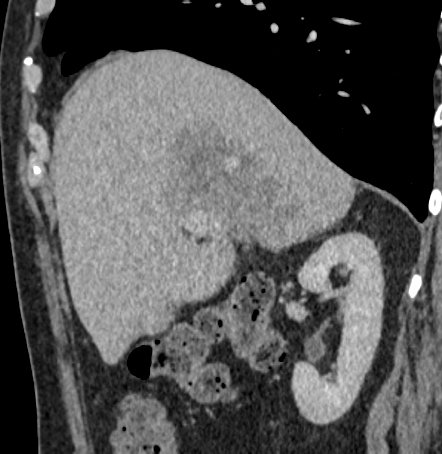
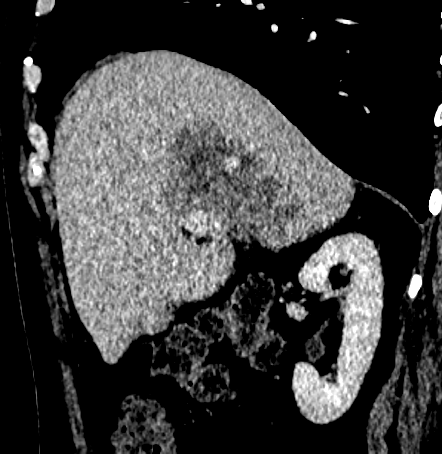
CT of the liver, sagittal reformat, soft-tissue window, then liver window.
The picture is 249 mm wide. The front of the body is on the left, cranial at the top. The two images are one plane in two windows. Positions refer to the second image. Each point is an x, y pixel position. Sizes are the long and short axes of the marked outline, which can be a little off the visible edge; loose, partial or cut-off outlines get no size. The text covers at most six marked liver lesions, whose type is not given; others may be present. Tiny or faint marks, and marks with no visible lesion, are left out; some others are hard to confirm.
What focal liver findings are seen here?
This plane shows a lobulated hypoattenuating lesion in the liver, about 8.3 x 5.0 cm overall.
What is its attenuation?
Its attenuation is about 65 HU; the adjacent liver is about 95 HU. Its attenuation is heterogeneous, from about 35 to 90 HU. It could be a cluster of lesions or two adjacent lesions that have merged.